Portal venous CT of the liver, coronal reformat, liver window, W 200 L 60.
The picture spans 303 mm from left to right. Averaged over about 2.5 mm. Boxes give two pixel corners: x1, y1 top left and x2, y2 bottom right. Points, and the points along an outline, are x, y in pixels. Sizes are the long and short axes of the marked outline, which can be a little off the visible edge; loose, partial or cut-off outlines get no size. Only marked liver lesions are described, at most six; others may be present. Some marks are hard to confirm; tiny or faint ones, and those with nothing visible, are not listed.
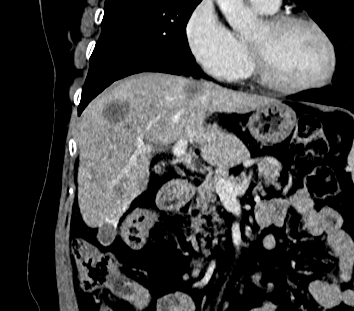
Four focal liver lesions are marked on this plane. (1) Hypoattenuating, poorly enhancing focal lesion, 23 x 20 mm, in the right liver lobe, within x1=103 y1=99 x2=128 y2=123. (2) Ovoid hypoattenuating, poorly enhancing focal lesion, 20 x 14 mm, in the right lobe, within x1=97 y1=223 x2=114 y2=244. (3) Ovoid poorly enhancing, hypoattenuating focal lesion, 18 x 14 mm, in the liver, within x1=183 y1=81 x2=202 y2=98. (4) Hypoattenuating focal lesion, 9 mm, in the right liver lobe, within x1=114 y1=186 x2=123 y2=195. Lesion 1's attenuation is about 40 HU; the adjacent liver is about 80 HU.